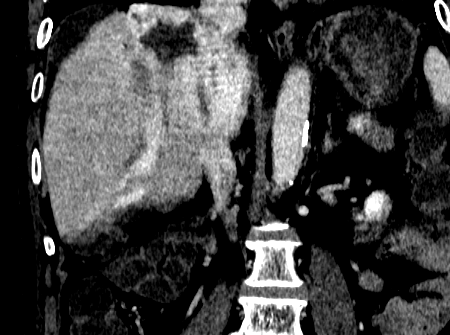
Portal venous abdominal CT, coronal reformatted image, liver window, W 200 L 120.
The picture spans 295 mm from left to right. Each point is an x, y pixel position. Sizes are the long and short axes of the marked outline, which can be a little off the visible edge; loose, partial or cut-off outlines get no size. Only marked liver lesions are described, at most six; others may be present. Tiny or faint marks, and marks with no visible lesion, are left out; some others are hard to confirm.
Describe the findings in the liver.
This plane shows a large lesion with heterogeneous contrast enhancement in the liver, subcapsular.
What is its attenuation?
It is partially enhancing, ranging from about 35 to 195 HU. Its outline is notched, as when neighboring lesions touch.
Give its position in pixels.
Position: (171, 33).